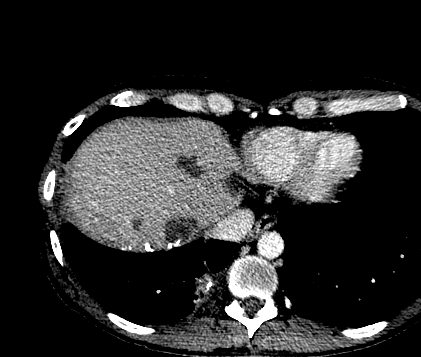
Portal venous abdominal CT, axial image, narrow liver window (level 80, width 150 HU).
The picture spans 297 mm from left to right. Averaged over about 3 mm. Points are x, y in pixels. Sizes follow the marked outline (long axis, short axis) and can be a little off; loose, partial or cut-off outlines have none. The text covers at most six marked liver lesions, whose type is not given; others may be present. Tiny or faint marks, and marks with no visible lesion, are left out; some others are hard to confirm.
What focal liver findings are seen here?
Four focal liver lesions are marked on this slice. (1) Oval poorly enhancing, hypoattenuating lesion, 25 x 19 mm, in the liver, subcapsular, at (177, 230). (2) 20 x 14 mm hypoattenuating, poorly enhancing lesion in the liver, at (188, 164). (3) Hypoattenuating lesion in the liver, at (233, 183). It is larger on the slices below. (4) Hypoattenuating lesion in the liver, at (137, 223). It is larger on the slices below.
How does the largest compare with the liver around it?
Lesion 1 measures about 40 HU against about 85 HU in the liver around it.